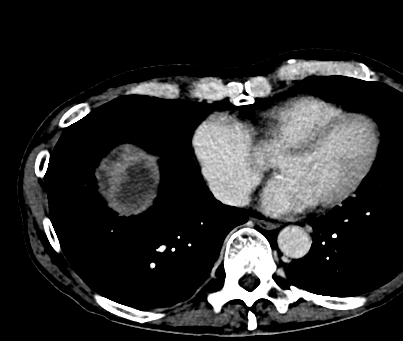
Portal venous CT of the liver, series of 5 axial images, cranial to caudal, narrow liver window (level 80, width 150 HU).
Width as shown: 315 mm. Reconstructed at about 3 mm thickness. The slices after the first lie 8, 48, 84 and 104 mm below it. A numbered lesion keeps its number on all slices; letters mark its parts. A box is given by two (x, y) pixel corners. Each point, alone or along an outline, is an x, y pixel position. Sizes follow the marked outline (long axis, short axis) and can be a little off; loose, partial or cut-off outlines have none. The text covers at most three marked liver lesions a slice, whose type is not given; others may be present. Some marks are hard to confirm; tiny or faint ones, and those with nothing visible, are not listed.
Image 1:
One marked liver lesion appears as two separate parts on this slice. (1a) Hypoattenuating part, in the right lobe, at (139, 183). This slice passes near its upper end. (1b) Poorly enhancing, hypoattenuating part, in the right liver lobe, subcapsular, at (117, 154). It is larger on the slices below. Part 1a measures about 40 HU against about 65 HU in the liver around it.
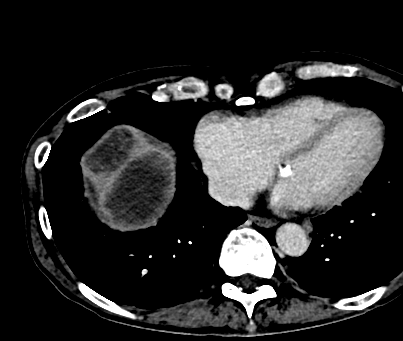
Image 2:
(1) A large hypoattenuating lesion is seen mostly in the right hepatic lobe, subcapsular. This slice passes near its upper end. Its attenuation is about 30 HU; the adjacent liver is about 95 HU. It may consist of adjoining lesions. It lies at (142, 188).
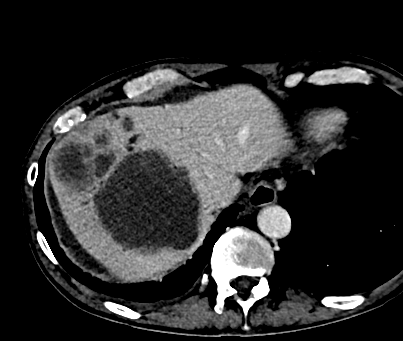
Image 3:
This slice shows two marked areas that join into one lesion outside it. (1a) Lobulated hypoattenuating part mostly in the right hepatic lobe, 130 by 77 mm overall, within (53, 133)-(199, 252). (1b) 12 by 9 mm hypoattenuating part in the right hepatic lobe, within (121, 117)-(133, 130). Part 1a measures about 30 HU against about 90 HU in the liver around it. It may consist of adjoining lesions.
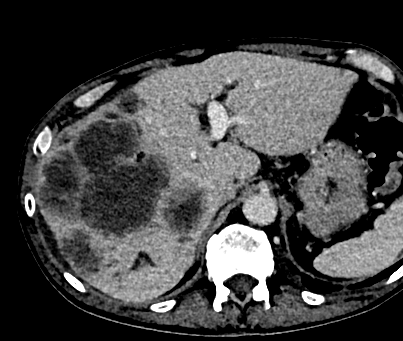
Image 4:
This slice shows three marked areas that join into one lesion outside it. (1a) Poorly enhancing, hypoattenuating part, 133 by 94 mm overall, mostly in the right hepatic lobe, within (36, 112)-(205, 235). (1b) Ovoid hypoattenuating, poorly enhancing part, 36 by 24 mm, in the right lobe, toward the back, within (60, 232)-(100, 273). (1c) 19 by 18 mm rounded hypoattenuating, poorly enhancing part in the right lobe, toward the front, within (117, 91)-(140, 113). Part 1a measures about 35 HU against about 85 HU in the liver around it. It could be a cluster of lesions or two adjacent lesions that have merged.
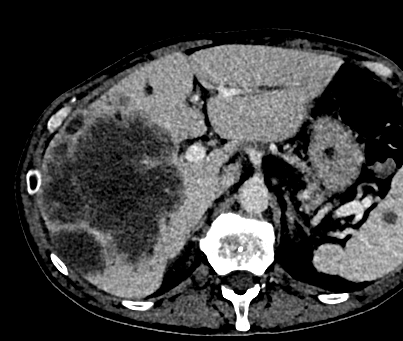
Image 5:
At least two marked liver lesions are seen on this slice. (1) 135 by 110 mm hypoattenuating, poorly enhancing lesion mostly in the right hepatic lobe, within (36, 112)-(183, 275). (2) Hypoattenuating lesion, 8 mm, in the liver, within (144, 85)-(152, 94). Lesion 1 is hypoattenuating to the liver parenchyma by about 55 HU (35 versus 90 HU).
Conclusion: Marked liver lesions, with areas that join one another between slices.